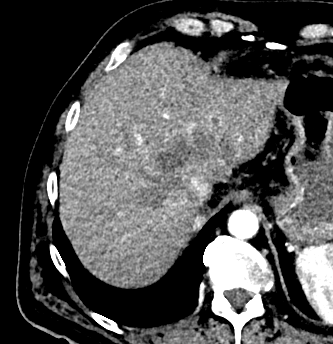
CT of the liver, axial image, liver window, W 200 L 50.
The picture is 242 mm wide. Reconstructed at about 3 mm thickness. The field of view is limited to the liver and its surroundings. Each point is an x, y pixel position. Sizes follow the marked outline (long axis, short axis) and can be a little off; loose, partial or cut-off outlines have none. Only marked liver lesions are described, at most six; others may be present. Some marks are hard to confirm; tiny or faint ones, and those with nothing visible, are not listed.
Findings: A large hypoattenuating lesion is seen in the liver. It measures about 45 HU against about 70 HU in the liver around it. It could be a cluster of lesions or two adjacent lesions that have merged. It lies at (181, 152).
Impression: Large hypoattenuating lesion in the liver.